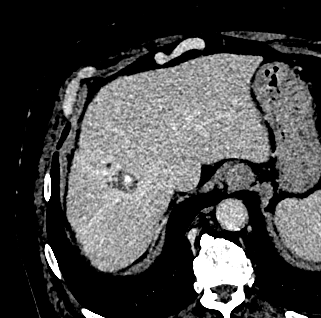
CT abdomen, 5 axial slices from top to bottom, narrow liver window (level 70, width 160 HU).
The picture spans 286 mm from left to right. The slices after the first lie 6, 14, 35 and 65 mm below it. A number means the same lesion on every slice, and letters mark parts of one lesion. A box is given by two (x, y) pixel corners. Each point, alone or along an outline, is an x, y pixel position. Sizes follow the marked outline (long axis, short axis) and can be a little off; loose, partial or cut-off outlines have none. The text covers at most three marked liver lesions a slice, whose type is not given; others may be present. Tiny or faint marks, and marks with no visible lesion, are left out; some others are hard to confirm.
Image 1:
Two marked liver lesions are seen on this slice. (1) Hypoattenuating lesion, in the right hepatic lobe, at (125, 182). (2) Hypoattenuating lesion, 4 mm, in the right lobe, within (107, 164)-(110, 167). Lesion 2 is too small to characterize. Lesion 1 measures about 70 HU against about 100 HU in the liver around it.
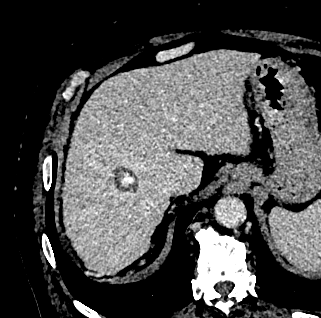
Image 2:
(1) An oval heterogeneous lesion is seen in the right hepatic lobe; it measures about 26 x 19 mm on this slice. Location on the image: (114, 167)-(137, 191).
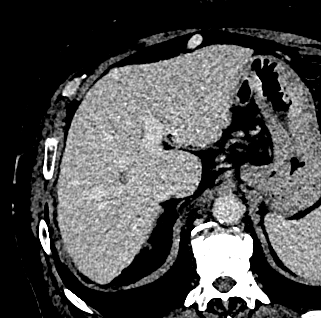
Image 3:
(1) This slice shows a hypoattenuating lesion in the right liver lobe. It is larger on the slices above. It lies at (122, 174).
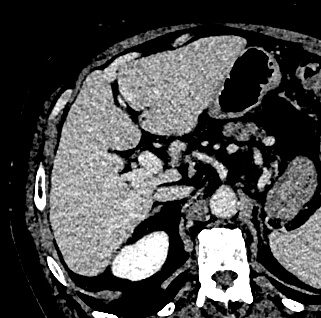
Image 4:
No focal liver lesion is marked on this slice. Liver attenuation is about 90 HU.
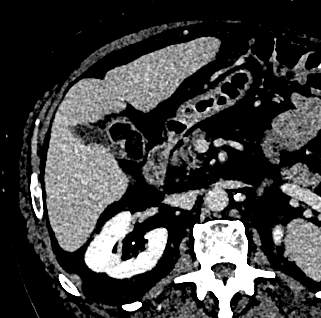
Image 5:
No marked lesion here. The liver measures about 90 HU.
Conclusion: The scan holds two marked liver lesions in the right lobe.